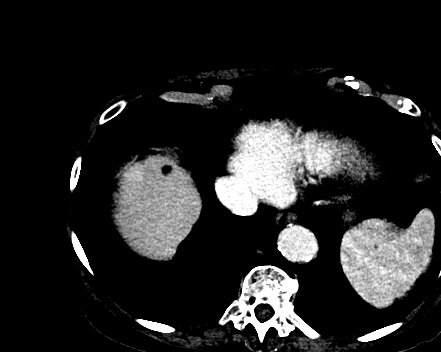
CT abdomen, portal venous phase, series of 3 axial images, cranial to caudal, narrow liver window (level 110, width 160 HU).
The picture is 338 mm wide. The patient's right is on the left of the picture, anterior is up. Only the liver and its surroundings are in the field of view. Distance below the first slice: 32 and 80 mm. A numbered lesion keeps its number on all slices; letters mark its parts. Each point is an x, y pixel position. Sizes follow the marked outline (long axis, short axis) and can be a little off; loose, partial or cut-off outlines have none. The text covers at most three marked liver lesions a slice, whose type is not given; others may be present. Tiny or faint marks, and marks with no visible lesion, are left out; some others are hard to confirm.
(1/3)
(1) This slice shows a hypoattenuating lesion in the right lobe, about 8 mm. It is too small to characterize. It lies at (166, 169).
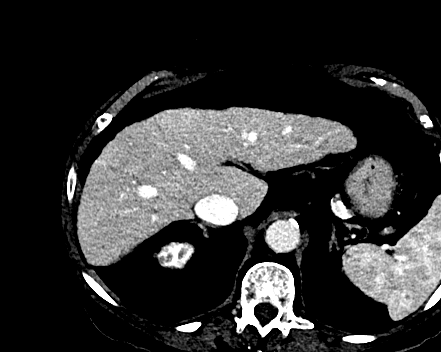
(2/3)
No focal liver lesion is marked on this slice. Liver attenuation is about 130 HU.
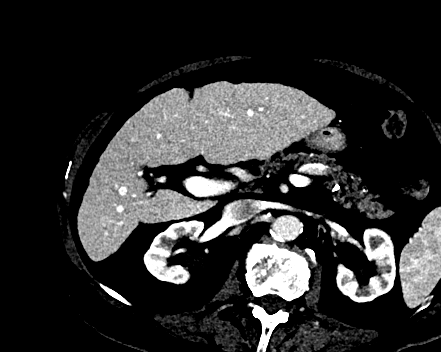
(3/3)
No marked lesion here. The liver measures about 130 HU.
IMPRESSION: The scan holds one marked liver lesion in the right lobe.